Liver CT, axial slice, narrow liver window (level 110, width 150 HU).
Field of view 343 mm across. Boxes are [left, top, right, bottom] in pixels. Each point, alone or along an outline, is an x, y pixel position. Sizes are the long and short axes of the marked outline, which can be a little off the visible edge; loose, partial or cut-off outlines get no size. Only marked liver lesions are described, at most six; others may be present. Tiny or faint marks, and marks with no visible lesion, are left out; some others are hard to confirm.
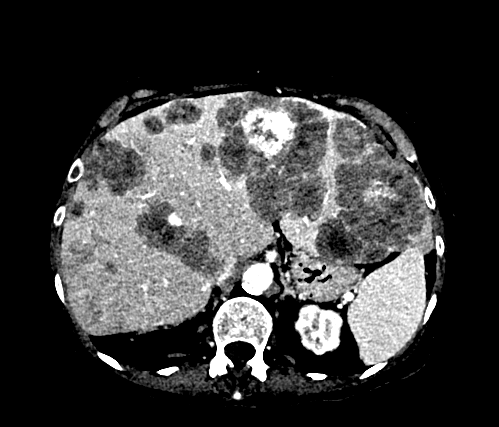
On this image: There are nine marked areas on this slice; they are parts of five liver lesions. (1a) Lobulated heterogeneous part mostly in the left hepatic lobe, 16.1 x 8.4 cm overall, within [201, 93, 420, 264]. (1b) Lobulated hypoattenuating part, 6.8 x 3.0 cm overall, in the liver, outline 154,201 166,203 171,208 172,214 178,222 189,231 203,231 206,234 211,255 222,264 217,274 211,275 194,269 185,264 176,255 149,245 146,242 137,230 137,219 149,204. (1c) 4.4 x 3.6 cm hypoattenuating part mainly in the right lobe, within [84, 140, 145, 195]. (1d) 2.6 x 1.5 cm oval hypoattenuating part mostly in the left hepatic lobe, within [164, 101, 200, 122]. (1e) Rounded hypoattenuating part, 1.4 x 1.2 cm, in the liver, within [144, 116, 163, 133]. (2) Hypoattenuating focal lesion, 1.2 x 1.0 cm, in the right hepatic lobe, within [69, 201, 84, 216]. Part 1a's attenuation is heterogeneous, from about 60 to 185 HU. It may consist of adjoining lesions.
IMPRESSION: Multiple liver lesions in both lobes, up to 16.1 cm here.